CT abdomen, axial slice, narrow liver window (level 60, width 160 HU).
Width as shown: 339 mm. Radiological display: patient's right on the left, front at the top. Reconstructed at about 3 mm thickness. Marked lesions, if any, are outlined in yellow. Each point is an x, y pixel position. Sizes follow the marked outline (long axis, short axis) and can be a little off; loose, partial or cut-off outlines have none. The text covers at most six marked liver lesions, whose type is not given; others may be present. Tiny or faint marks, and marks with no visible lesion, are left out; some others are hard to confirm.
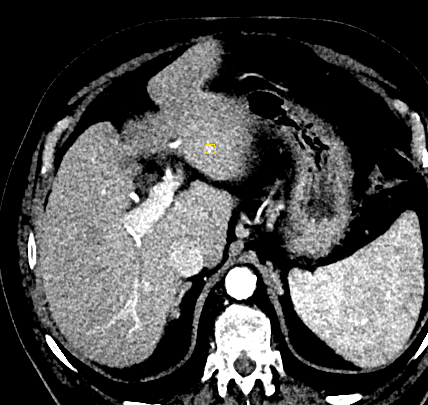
- Findings: This slice shows a hyperattenuating focal lesion in the left hepatic lobe, about 8 mm. At this size it is too small to characterize.
- Impression: Hyperattenuating focal lesion in the left hepatic lobe, up to 8 mm here.